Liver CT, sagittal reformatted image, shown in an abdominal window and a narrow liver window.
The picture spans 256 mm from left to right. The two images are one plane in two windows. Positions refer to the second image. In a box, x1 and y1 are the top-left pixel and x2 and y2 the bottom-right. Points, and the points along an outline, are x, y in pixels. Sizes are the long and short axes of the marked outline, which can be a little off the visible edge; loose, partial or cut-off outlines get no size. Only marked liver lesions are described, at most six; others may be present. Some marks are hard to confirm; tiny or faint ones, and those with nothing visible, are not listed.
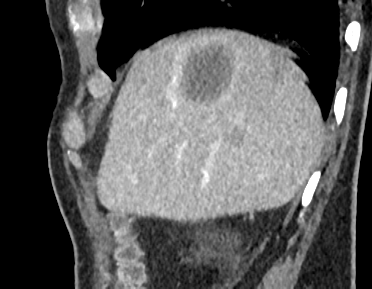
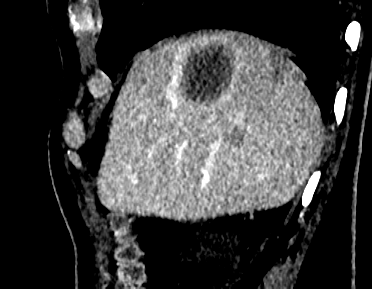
Three marked liver lesions are seen on this plane. (1) Hypoattenuating mass, 45 by 34 mm, in the right hepatic lobe, within x1=183 y1=44 x2=232 y2=103. (2) 22 by 11 mm hypoattenuating lesion in the right liver lobe, toward the back, within x1=271 y1=48 x2=287 y2=79. (3) Hypoattenuating lesion in the right liver lobe, at (236, 139). Only its margin lies in this plane. Lesion 1's attenuation is about 40 HU; the adjacent liver is about 115 HU. Its attenuation is heterogeneous, from about 10 to 70 HU.